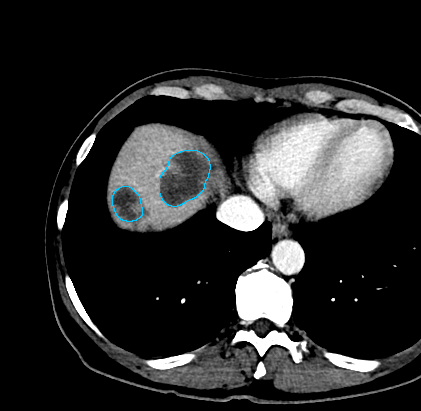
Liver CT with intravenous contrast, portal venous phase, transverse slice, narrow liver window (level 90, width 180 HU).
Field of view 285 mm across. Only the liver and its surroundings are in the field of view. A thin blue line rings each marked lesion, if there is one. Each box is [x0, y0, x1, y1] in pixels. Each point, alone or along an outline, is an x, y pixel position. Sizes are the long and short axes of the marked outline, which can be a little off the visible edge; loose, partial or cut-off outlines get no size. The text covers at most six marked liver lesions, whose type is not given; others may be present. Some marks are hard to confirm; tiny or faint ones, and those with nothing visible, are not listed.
FINDINGS: This slice shows two marked liver lesions. (1) 4.1 x 2.9 cm hypoattenuating, poorly enhancing mass in the liver, at (184, 179). (2) 2.4 x 1.8 cm hypoattenuating, poorly enhancing lesion in the right liver lobe, at (126, 202). Lesion 1 is hypoattenuating to the liver parenchyma by about 65 HU (45 versus 110 HU).
Conclusion: Multiple liver lesions, up to 4.1 cm here.